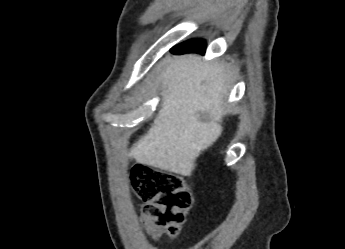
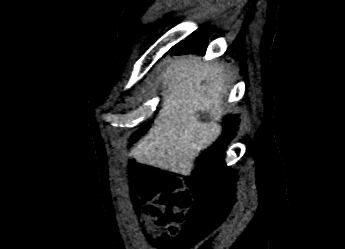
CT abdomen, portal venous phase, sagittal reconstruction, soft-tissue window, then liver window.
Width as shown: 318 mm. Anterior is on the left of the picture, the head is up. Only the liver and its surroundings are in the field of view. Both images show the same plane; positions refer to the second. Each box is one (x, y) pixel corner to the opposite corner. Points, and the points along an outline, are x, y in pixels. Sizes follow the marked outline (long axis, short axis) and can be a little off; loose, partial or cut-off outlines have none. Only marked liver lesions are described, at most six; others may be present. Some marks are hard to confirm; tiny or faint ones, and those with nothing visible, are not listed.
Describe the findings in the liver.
This plane shows a hypoattenuating, poorly enhancing focal lesion in the right lobe, about 11 x 10 mm.
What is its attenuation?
It measures about 55 HU against about 115 HU in the liver around it.
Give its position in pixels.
Its outline runs through 202,112 208,113 209,120 203,122 199,119 199,115.